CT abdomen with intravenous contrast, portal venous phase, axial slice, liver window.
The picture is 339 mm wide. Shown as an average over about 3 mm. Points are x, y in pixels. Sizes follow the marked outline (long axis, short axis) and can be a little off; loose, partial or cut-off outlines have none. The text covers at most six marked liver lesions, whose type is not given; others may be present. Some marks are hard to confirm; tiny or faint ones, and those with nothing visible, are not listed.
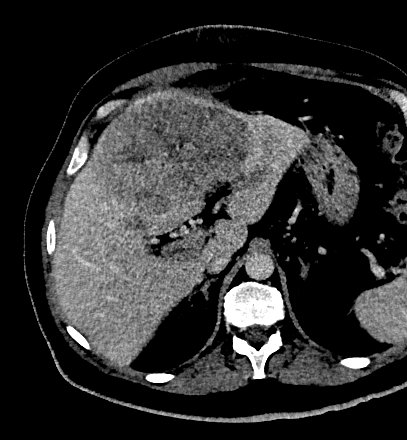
{"findings": "One marked liver lesion appears as at least two separate parts on this slice. (1a) Lobulated hypoattenuating part in the liver, 140 by 100 mm overall, at (148, 157). (1b) 17 by 13 mm poorly enhancing, hypoattenuating part in the right lobe, at (137, 223).", "appearance": "Part 1a is hypoattenuating to the liver parenchyma by about 25 HU (70 versus 95 HU). It may consist of adjoining lesions."}